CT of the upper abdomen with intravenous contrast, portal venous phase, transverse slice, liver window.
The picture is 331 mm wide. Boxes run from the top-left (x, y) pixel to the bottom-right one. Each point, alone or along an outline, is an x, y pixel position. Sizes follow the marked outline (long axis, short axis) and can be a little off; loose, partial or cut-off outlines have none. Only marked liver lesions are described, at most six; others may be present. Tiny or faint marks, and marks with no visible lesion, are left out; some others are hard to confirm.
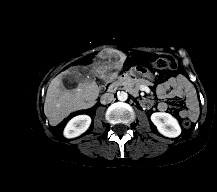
Description: Large lobulated hypoattenuating mass lesion in the liver. It is hypoattenuating to the liver parenchyma by about 25 HU (75 versus 100 HU). It may consist of adjoining lesions. Position: (109, 65).
Summary: Large lobulated hypoattenuating mass lesion in the liver on this slice.